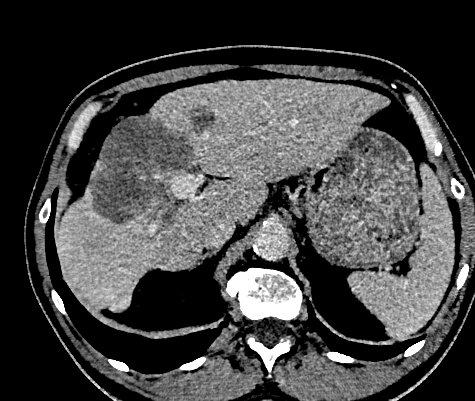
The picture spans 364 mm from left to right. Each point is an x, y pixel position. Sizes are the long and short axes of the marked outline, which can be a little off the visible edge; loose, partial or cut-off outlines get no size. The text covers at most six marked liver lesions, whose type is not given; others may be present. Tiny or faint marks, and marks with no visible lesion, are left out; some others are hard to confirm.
Liver CT, portal venous phase, axial image, liver window, W 200 L 70.
This slice shows two marked areas that join into one lesion outside it. (1a) Poorly enhancing, hypoattenuating part, 90 by 60 mm, mostly in the right hepatic lobe, abutting the liver capsule, at (138, 149). (1b) Round hypoattenuating, poorly enhancing part, 22 by 21 mm, in the liver, at (201, 118). Part 1a is hypoattenuating to the liver parenchyma by about 40 HU (45 versus 85 HU).